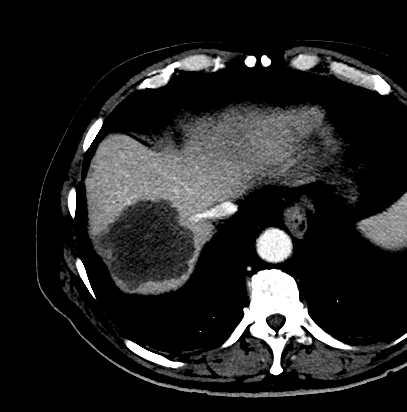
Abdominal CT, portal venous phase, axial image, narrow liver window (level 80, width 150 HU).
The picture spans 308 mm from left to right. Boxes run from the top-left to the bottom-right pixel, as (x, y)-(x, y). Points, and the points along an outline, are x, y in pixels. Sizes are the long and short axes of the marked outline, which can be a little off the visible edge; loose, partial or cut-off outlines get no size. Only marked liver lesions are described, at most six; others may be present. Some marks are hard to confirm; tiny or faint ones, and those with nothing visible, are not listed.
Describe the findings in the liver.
A large hypoattenuating mass lesion is seen in the right liver lobe.
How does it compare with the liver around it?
Its attenuation is about 25 HU; the adjacent liver is about 85 HU. It is well defined.
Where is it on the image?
Location on the image: (150, 244).